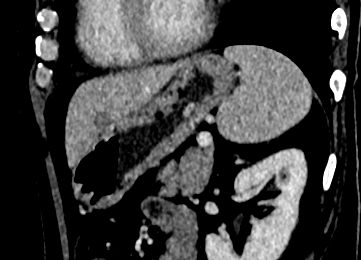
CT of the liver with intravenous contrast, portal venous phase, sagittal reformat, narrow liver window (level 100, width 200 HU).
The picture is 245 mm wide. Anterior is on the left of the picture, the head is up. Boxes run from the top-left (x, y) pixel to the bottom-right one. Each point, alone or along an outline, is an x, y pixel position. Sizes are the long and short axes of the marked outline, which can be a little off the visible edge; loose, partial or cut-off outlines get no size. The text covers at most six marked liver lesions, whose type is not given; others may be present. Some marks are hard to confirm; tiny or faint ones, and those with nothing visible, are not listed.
Hypoattenuating focal lesion in the left liver lobe, about 1.4 x 1.2 cm. Its attenuation is about 75 HU; the adjacent liver is about 105 HU. Its outline runs through 99,112 107,113 111,121 110,126 104,131 97,127 94,123 96,115.